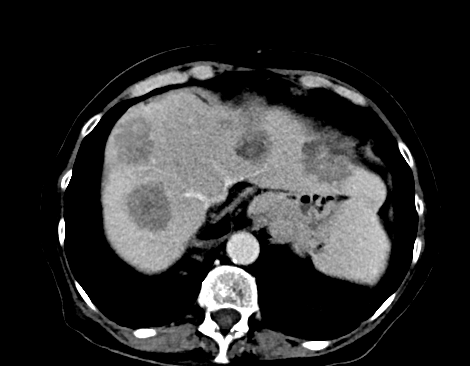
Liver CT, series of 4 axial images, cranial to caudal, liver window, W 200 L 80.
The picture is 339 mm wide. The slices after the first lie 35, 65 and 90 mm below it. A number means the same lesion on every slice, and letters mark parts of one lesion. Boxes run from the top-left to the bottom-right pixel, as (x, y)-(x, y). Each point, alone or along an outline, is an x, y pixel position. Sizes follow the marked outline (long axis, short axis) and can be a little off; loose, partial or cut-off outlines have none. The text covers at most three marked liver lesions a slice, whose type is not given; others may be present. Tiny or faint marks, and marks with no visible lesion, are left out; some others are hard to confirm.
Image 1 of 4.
Four marked liver lesions are seen on this slice. (1) Round hypoattenuating lesion, 40 x 37 mm, in the left lobe, within (302, 136)-(353, 184). (2) Round hypoattenuating lesion, 37 x 32 mm, in the liver, within (126, 183)-(171, 231). (3) 36 x 30 mm hypoattenuating mass in the liver, within (112, 117)-(153, 166). Lesion 1 measures about 70 HU against about 105 HU in the liver around it.
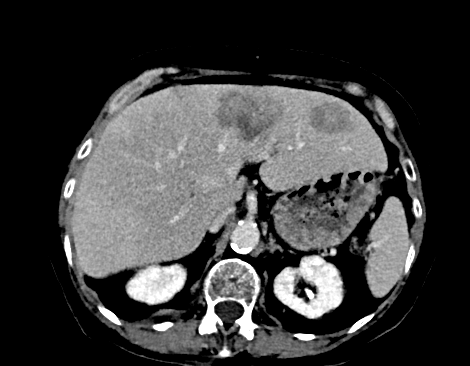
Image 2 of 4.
This slice shows two marked liver lesions. (4) 47 x 38 mm hypoattenuating lesion in the left hepatic lobe, within (216, 89)-(280, 141). (1) 32 x 22 mm oval hypoattenuating mass lesion in the left lobe, within (310, 102)-(352, 133). Lesion 4 is hypoattenuating to the liver parenchyma by about 30 HU (75 versus 105 HU).
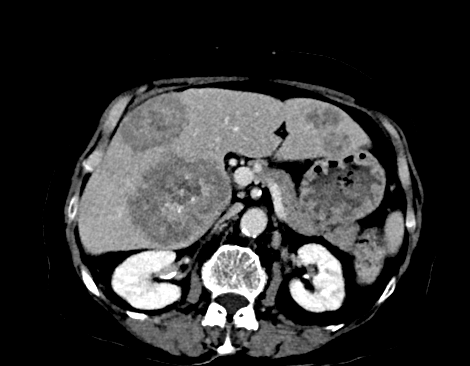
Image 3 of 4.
This slice shows four marked areas, which belong to two liver lesions. (5a) 75 x 61 mm hypoattenuating part in the liver, within (127, 152)-(228, 246). (5b) Oval hypoattenuating part, 52 x 34 mm, in the liver, within (119, 95)-(186, 151). (6a) 25 x 13 mm hypoattenuating part in the left hepatic lobe, within (306, 109)-(340, 126). Part 5a's attenuation is about 75 HU; the adjacent liver is about 105 HU.
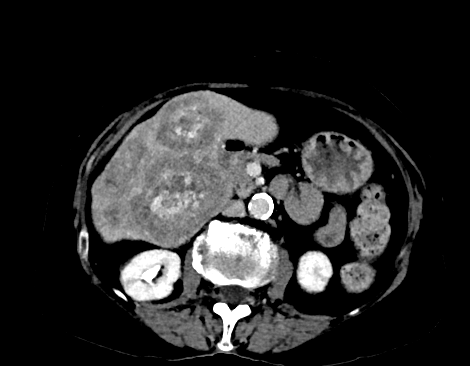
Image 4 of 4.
(5) There is a faintly hypoattenuating lesion in the liver, measuring about 116 x 83 mm overall. Its attenuation is about 80 HU; the adjacent liver is about 95 HU. Its attenuation is heterogeneous, from about 65 to 115 HU. It lies within (103, 93)-(228, 244).
Impression: Six marked liver lesions are seen on these slices in both lobes. The largest has a longest axial diameter of 119 mm over all slices, spans 108 mm from top to bottom and holds about 400 mL.